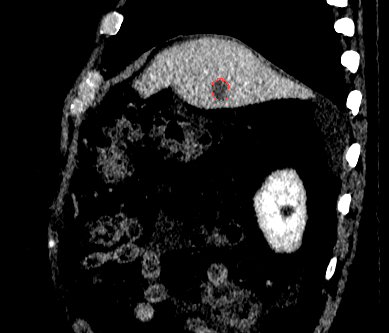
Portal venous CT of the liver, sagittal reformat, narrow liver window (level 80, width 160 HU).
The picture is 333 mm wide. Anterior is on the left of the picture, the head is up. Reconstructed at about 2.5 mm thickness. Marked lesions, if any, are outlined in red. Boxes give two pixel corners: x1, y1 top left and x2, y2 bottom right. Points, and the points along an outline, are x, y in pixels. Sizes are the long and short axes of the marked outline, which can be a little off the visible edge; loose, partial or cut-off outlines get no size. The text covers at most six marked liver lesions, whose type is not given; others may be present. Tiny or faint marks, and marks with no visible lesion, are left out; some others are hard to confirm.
On this image: Oval poorly enhancing, hypoattenuating focal lesion in the liver, about 1.9 x 1.4 cm. Its attenuation is about 45 HU; the adjacent liver is about 100 HU.
Summary: Oval poorly enhancing, hypoattenuating focal lesion in the liver, 1.9 cm on this plane.